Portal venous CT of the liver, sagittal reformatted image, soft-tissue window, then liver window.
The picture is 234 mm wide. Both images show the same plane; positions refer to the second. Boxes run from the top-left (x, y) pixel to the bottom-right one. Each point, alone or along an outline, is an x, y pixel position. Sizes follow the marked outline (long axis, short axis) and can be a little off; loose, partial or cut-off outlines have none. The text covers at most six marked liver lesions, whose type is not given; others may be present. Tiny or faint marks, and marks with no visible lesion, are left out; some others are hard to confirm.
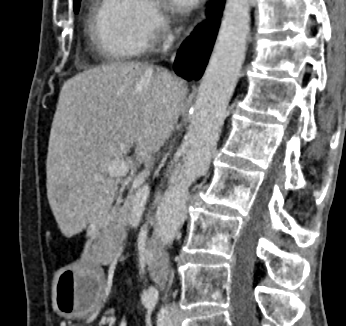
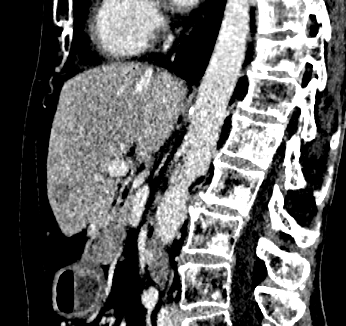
Findings: A round hypoattenuating lesion is seen in the left lobe; it measures about 1.5 x 1.3 cm on this plane. It is hypoattenuating to the liver parenchyma by about 20 HU (70 versus 90 HU). Location on the image: (51, 183) to (69, 203).
Impression: Round hypoattenuating lesion in the left lobe, 1.5 cm on this plane.